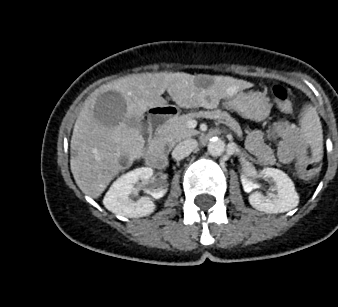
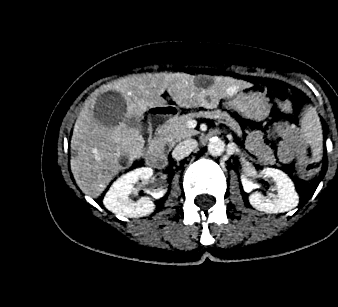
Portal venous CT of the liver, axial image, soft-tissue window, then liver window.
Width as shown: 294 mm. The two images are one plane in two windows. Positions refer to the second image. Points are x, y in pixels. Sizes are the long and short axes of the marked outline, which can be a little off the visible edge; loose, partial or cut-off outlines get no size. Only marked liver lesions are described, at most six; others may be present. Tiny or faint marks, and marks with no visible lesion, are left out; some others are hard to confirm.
Description: Five marked liver lesions are seen on this slice. (1) 4.4 x 3.3 cm hypoattenuating, poorly enhancing mass in the right lobe, anteriorly, at (109, 110). (2) 1.7 x 1.3 cm ovoid poorly enhancing, hypoattenuating lesion in the left lobe, subcapsular, at (202, 81). (3) 1.1 x 1.0 cm hypoattenuating lesion in the right hepatic lobe, abutting the liver capsule, at (124, 161). (4) 1.0 x 0.8 cm round hypoattenuating lesion in the liver, at (209, 100). (5) Hyperattenuating focal lesion, 0.9 x 0.6 cm, in the left liver lobe, at (231, 91). Lesion 5 is too small to characterize. Lesion 1 measures about 50 HU against about 100 HU in the liver around it.
Summary: Five liver lesions in both lobes, the largest 4.4 cm on this slice.